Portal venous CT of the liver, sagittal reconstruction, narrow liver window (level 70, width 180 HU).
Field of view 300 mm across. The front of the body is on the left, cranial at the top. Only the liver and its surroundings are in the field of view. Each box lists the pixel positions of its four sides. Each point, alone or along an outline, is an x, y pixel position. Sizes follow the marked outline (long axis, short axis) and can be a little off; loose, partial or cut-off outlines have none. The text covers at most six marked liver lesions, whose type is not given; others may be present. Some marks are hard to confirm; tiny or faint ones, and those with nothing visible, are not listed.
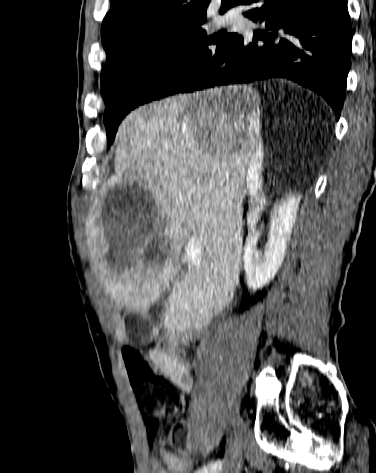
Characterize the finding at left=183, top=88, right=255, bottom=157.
Rounded hypoattenuating lesion in the liver, subcapsular, about 6.2 x 5.7 cm. It measures about 70 HU against about 95 HU in the liver around it.
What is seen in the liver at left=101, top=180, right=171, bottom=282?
Poorly enhancing, hypoattenuating lesion in the liver, about 8.2 x 5.4 cm. Its attenuation is about 50 HU; the adjacent liver is about 90 HU.